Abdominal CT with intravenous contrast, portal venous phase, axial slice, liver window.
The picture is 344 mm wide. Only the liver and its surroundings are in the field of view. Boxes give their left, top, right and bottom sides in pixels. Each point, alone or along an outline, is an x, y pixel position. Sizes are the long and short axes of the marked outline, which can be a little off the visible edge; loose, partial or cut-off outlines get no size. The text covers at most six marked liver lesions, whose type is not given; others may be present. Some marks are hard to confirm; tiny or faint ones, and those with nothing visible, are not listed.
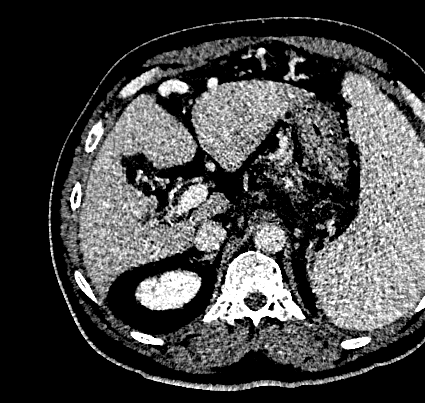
This slice shows a lobulated mildly hypoattenuating mass in the left hepatic lobe. This slice passes near its lower end. It is hypoattenuating to the liver parenchyma by about 15 HU (90 versus 105 HU). It could be a cluster of lesions or two adjacent lesions that have merged. It lies at (242, 115).